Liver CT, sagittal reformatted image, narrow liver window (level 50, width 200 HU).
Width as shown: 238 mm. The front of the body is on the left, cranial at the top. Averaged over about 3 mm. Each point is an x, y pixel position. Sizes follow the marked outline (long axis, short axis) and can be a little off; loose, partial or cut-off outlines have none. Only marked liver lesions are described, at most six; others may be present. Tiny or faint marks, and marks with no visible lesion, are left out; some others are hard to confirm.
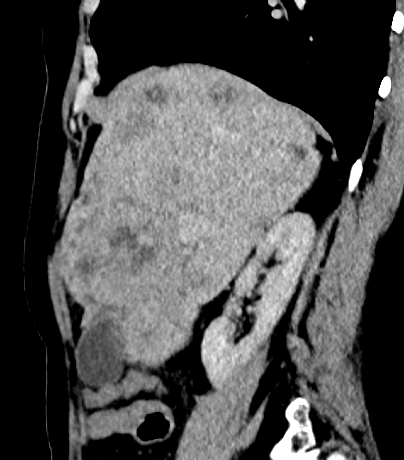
This plane shows at least six marked areas, which belong to at least four liver lesions. (1a) Large lobulated heterogeneous part, in the liver, at (113, 235). (1b) Hypoattenuating part in the liver, at (101, 310). (1c) Hypoattenuating part, in the liver, at (137, 124). (2) 15 by 13 mm round hypoattenuating focal lesion in the right liver lobe, at (223, 95). (3) Hypoattenuating lesion, 14 by 12 mm, in the liver, at (157, 95). (4) Hypoattenuating lesion, 11 by 7 mm, in the right liver lobe, posteriorly, at (298, 151). Part 1a may consist of adjoining lesions.